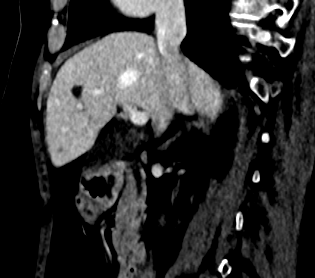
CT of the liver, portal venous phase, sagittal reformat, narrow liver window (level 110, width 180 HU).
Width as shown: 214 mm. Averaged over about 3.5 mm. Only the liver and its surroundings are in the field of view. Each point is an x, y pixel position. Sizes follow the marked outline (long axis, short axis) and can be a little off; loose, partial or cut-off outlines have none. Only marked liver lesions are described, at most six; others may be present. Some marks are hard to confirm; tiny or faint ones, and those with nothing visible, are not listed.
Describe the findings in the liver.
An ovoid hypoattenuating focal lesion is seen in the left hepatic lobe; it measures about 1.0 x 0.7 cm on this plane.
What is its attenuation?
Its attenuation is about 20 HU; the adjacent liver is about 135 HU. It is well defined.
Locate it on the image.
It lies at (77, 89).